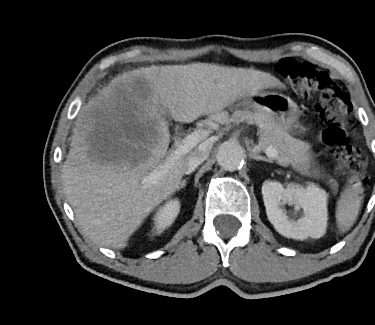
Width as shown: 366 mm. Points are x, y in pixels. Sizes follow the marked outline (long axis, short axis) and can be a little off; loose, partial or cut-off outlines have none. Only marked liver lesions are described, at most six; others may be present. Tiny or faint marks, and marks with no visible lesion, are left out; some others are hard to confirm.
CT of the liver, portal venous phase, transverse slice, soft-tissue window, W 360 L 60.
This slice shows a poorly enhancing, hypoattenuating lesion mainly in the right lobe, about 100 by 78 mm. It measures about 40 HU against about 80 HU in the liver around it.